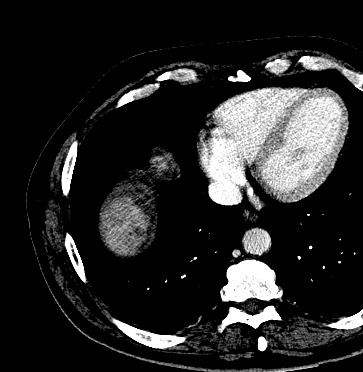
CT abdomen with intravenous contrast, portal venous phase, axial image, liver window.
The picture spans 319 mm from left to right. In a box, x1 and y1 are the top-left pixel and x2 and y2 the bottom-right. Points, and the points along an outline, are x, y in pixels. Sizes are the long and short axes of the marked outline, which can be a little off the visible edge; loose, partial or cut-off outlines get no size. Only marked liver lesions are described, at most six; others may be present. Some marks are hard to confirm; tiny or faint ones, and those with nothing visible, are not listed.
On this image: Hypoattenuating focal lesion in the right liver lobe. It is larger on the slices below. Location on the image: (138, 231).
Impression: Hypoattenuating focal lesion in the right liver lobe on this slice.